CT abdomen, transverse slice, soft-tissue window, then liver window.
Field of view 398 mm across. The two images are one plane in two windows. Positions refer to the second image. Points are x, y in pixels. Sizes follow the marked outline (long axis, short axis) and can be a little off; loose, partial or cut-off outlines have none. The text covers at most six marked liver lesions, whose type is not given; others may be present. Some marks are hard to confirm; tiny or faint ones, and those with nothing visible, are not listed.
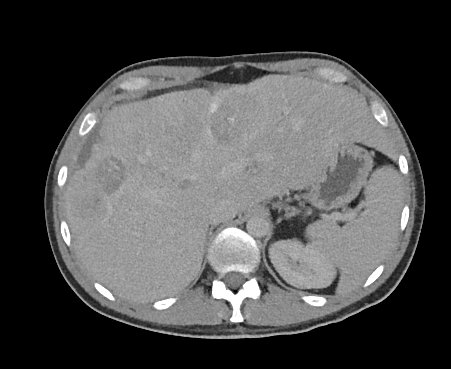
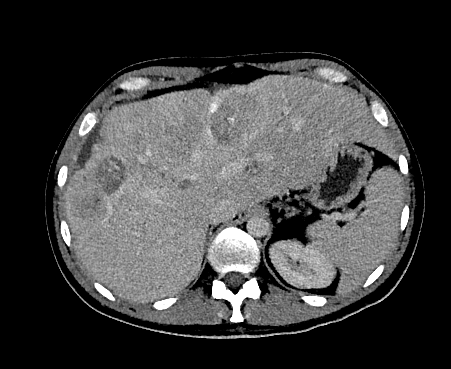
FINDINGS: This slice shows at least four marked liver lesions. (1) Large ovoid heterogeneous mass lesion in the right liver lobe, at (97, 191). It is larger on the slices above. (2) 5.3 x 3.6 cm oval slightly hypoattenuating mass in the left liver lobe, at (237, 115). (3) Mildly hypoattenuating mass lesion, in the liver, at (181, 139). (4) 0.9 x 0.7 cm hypoattenuating focal lesion in the liver, at (185, 184). At this size, lesion 4 is too small to characterize.
IMPRESSION: Multiple liver lesions in both lobes.